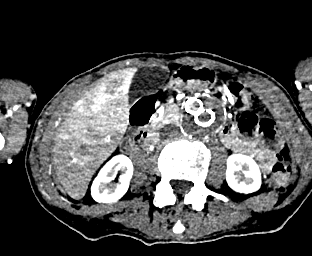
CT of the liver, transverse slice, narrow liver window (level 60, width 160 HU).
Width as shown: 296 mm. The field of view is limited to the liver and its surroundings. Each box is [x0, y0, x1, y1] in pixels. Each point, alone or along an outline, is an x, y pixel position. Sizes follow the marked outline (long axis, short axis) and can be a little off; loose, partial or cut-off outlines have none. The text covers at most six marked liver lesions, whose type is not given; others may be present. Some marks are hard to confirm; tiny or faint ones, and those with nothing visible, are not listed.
- Findings: An oval focal lesion is seen in the liver. This slice passes near its upper end.
- Position: (115, 84).
- Impression: Oval focal lesion in the liver on this slice.